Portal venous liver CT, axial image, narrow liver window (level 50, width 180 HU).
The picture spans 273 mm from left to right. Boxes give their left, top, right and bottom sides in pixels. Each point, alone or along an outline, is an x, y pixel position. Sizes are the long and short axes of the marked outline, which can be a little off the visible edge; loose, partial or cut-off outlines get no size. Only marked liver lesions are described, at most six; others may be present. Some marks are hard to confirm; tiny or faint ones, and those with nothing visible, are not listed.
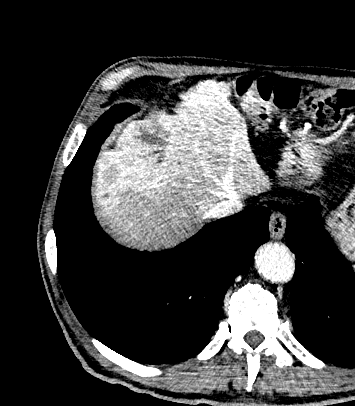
Three focal liver lesions are marked on this slice. (1) Lesion in the liver, at (152, 134). (2) 1.4 x 1.2 cm lesion in the right hepatic lobe, outline (111, 166) (117, 169) (118, 175) (114, 181) (108, 182) (105, 181) (102, 177) (102, 173) (105, 169). (3) 0.4 cm hypoattenuating focal lesion in the right hepatic lobe, within left=104, top=194, right=108, bottom=197. At this size, lesion 3 is too small to characterize. Lesion 1 enhances only in part, measuring from about 35 to 100 HU.